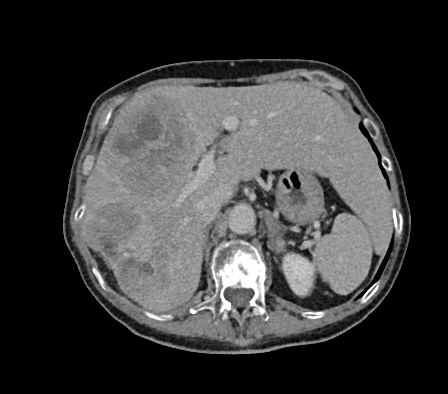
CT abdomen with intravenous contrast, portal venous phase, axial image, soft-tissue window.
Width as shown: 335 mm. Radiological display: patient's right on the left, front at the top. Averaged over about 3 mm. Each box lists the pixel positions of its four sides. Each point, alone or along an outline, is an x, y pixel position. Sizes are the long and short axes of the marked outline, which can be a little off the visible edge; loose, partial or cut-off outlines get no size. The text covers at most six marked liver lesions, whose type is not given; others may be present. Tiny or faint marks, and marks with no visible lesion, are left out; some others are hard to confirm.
Findings: At least two marked liver lesions are seen on this slice. (1) 79 by 63 mm hypoattenuating lesion in the liver, within left=106, top=93, right=194, bottom=197. (2) Large lobulated hypoattenuating lesion in the right liver lobe, at (114, 227). Lesion 1's attenuation is about 65 HU; the adjacent liver is about 85 HU. It is partially enhancing, ranging from about 25 to 85 HU.
IMPRESSION: Multiple liver lesions.